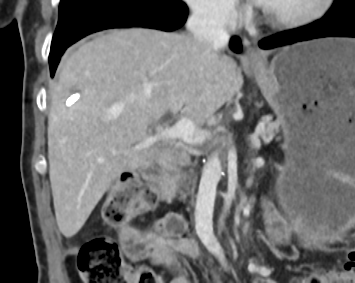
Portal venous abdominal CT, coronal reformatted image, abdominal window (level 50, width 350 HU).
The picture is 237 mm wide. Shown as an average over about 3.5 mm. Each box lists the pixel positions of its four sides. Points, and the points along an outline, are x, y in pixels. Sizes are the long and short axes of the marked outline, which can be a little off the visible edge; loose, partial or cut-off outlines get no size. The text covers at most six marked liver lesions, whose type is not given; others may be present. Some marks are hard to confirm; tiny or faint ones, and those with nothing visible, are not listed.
- Findings: Markedly hyperattenuating focal lesion in the right lobe. This plane passes near its edge.
- Appearance: It contains markedly hyperattenuating material (over 1000 HU) at (71, 99).
- Position: (71, 99).
- Impression: Markedly hyperattenuating focal lesion in the right lobe on this plane.